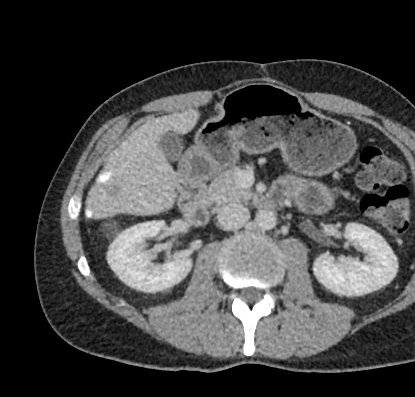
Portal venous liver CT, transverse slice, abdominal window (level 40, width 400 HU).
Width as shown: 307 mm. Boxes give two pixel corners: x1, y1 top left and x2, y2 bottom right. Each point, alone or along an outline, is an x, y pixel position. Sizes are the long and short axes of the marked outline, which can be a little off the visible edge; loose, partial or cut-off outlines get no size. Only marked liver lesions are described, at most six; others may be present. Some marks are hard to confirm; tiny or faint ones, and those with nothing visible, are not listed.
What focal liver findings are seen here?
A round hypoattenuating focal lesion is seen in the right hepatic lobe; it measures about 1.1 x 1.0 cm on this slice.
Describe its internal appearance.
It is hypoattenuating to the liver parenchyma by about 35 HU (65 versus 100 HU).
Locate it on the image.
Its edge follows 113,183 119,185 120,188 116,195 111,196 107,193 107,187.